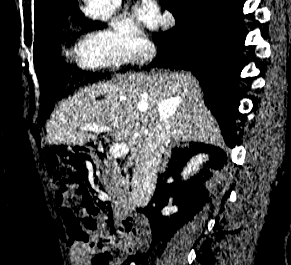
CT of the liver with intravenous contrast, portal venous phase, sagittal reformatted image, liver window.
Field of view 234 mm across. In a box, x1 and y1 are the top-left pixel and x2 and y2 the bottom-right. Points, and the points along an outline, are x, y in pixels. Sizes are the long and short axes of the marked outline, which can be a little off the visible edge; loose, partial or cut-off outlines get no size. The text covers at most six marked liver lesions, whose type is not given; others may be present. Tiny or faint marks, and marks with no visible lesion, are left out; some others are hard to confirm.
Hypoattenuating lesion in the liver, about 8 x 5 mm. It is too small to characterize. Position: x1=96 y1=95 x2=105 y2=100.